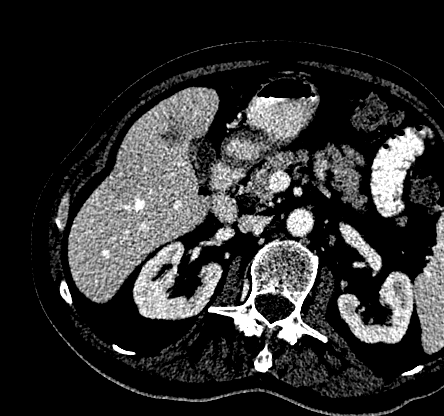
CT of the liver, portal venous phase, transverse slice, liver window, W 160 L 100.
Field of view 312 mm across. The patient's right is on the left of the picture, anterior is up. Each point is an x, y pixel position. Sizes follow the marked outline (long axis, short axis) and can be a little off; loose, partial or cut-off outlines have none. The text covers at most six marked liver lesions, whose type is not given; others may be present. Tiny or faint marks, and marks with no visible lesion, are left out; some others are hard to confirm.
Findings: There is a hypoattenuating lesion in the liver. It is larger on the slices below. It is hypoattenuating to the liver parenchyma by about 40 HU (75 versus 115 HU). Location on the image: (174, 133).
IMPRESSION: Hypoattenuating lesion in the liver on this slice.